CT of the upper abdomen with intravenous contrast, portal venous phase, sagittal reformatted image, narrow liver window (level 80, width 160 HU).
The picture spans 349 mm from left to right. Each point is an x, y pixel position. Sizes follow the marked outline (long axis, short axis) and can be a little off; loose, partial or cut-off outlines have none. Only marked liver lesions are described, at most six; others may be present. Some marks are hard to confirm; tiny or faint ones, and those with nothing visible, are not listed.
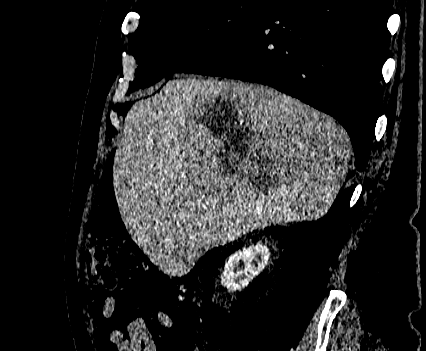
FINDINGS: Large hypoattenuating lesion mostly in the right hepatic lobe. It is hypoattenuating to the liver parenchyma by about 20 HU (65 versus 85 HU). It enhances only in part, measuring from about 20 to 95 HU. Its outline is notched, as when neighboring lesions touch. Location on the image: (240, 142).
Summary: Large hypoattenuating lesion mostly in the right hepatic lobe.